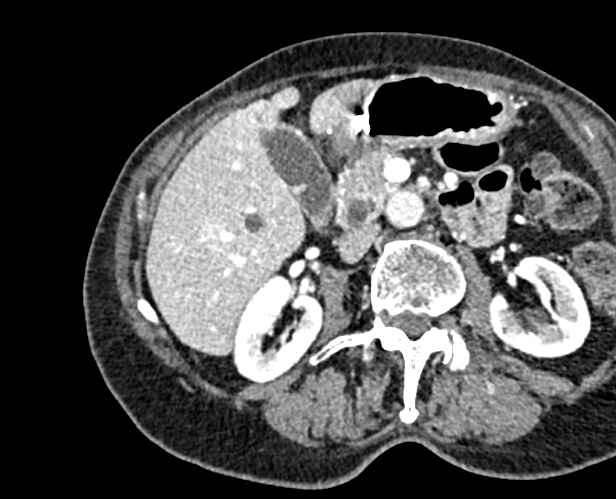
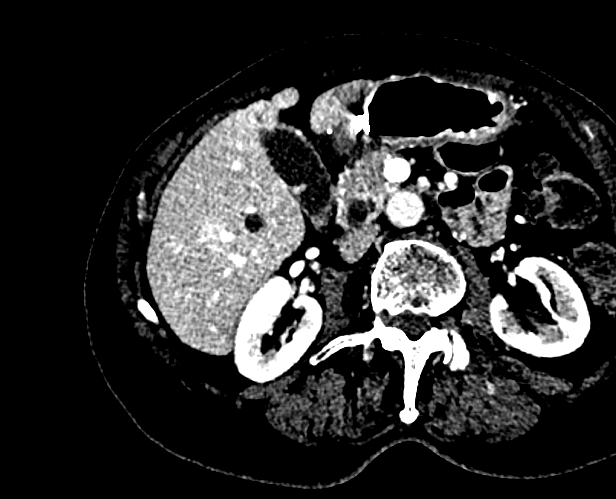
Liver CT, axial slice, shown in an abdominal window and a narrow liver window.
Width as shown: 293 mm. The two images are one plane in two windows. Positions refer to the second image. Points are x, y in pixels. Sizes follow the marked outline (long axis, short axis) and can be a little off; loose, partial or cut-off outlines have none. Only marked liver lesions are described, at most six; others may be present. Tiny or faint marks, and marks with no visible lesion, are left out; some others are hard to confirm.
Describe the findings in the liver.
A hypoattenuating lesion is seen in the right lobe; it measures about 9 mm on this slice. At this size it is too small to characterize.
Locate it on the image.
Position: (254, 223).